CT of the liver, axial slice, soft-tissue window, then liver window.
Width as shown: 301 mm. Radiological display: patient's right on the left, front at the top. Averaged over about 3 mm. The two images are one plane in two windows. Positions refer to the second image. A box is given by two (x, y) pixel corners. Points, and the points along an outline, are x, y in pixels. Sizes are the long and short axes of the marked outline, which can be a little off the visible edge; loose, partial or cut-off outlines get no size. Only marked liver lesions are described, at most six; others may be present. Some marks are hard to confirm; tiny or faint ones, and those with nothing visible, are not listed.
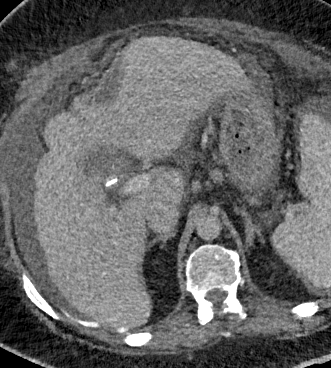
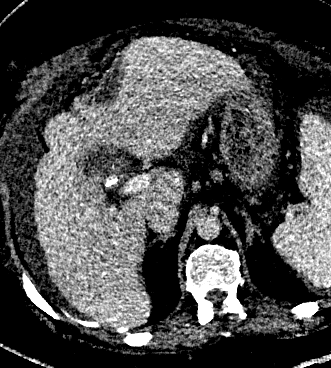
{"findings": "No liver lesion is outlined on this slice."}